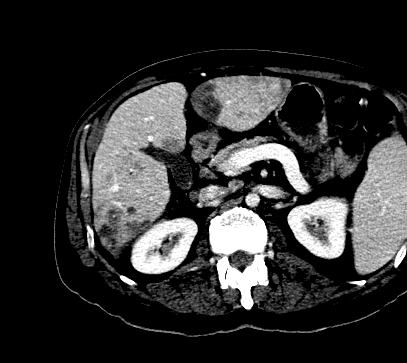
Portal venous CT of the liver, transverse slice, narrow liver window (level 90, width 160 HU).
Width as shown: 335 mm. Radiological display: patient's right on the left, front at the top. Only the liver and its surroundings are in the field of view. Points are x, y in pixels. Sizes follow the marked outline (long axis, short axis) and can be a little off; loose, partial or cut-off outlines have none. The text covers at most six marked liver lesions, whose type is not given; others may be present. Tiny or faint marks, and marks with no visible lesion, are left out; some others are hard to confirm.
FINDINGS: This slice shows four marked liver lesions. (1) Hypoattenuating lesion, in the right liver lobe, subcapsular, at (112, 234). It is larger on the slices above. (2) 31 by 20 mm oval poorly enhancing, hypoattenuating lesion mostly in the left hepatic lobe, at (209, 106). (3) 16 by 12 mm ovoid hypoattenuating focal lesion in the liver, at (171, 145). (4) 7 mm hypoattenuating lesion in the right lobe, at (130, 210). Lesion 4 is too small to characterize. Lesion 1 measures about 65 HU against about 105 HU in the liver around it. It enhances only in part, measuring from about 30 to 95 HU. It may consist of adjoining lesions.
Summary: Four liver lesions in both lobes on this slice. All are hypoattenuating to the liver.